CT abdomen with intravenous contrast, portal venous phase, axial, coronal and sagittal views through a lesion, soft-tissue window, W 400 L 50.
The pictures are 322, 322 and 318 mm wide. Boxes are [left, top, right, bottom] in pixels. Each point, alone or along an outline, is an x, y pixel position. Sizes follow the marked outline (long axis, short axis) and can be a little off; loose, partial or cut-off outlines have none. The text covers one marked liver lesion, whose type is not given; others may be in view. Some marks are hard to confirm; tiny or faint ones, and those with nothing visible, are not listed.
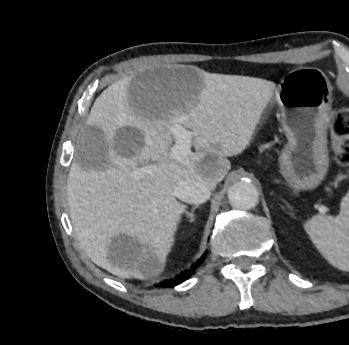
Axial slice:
There is a lobulated hypoattenuating, poorly enhancing lesion in the right lobe, measuring about 68 x 45 mm overall. Its attenuation is about 45 HU; the adjacent liver is about 105 HU. Its outline is notched, as when neighboring lesions touch. Its margin is well defined. Position: [74, 125, 144, 170].
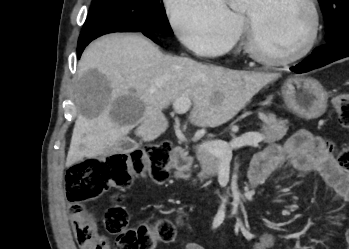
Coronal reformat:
71 x 44 mm overall. Location on the image: [71, 68, 144, 125].
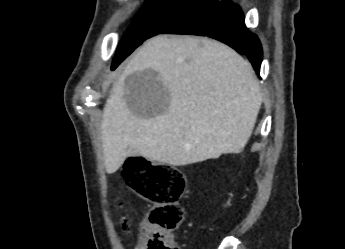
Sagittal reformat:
49 x 44 mm. Position: [122, 68, 171, 118].
Impression: The lesion spans 69 mm transverse, 47 mm anteroposterior and 54 mm craniocaudal, volume about 59 mL.